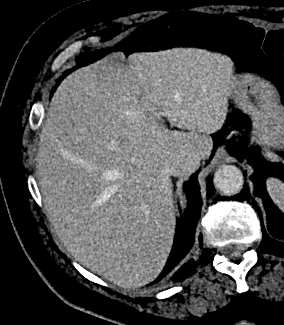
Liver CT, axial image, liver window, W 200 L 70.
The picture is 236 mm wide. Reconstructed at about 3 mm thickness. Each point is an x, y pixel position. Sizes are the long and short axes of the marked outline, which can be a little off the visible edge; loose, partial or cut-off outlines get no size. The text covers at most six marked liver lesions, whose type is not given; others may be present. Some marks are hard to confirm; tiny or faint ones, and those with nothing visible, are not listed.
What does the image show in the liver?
A hypoattenuating lesion is seen mostly in the right hepatic lobe, subcapsular.
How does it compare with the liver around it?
It is hypoattenuating to the liver parenchyma by about 20 HU (55 versus 75 HU).
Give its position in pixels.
Location on the image: (113, 62).